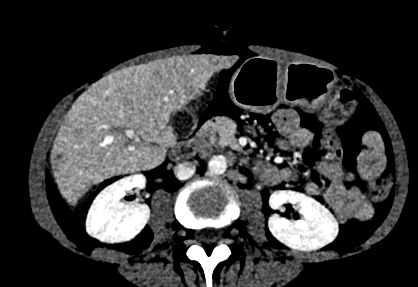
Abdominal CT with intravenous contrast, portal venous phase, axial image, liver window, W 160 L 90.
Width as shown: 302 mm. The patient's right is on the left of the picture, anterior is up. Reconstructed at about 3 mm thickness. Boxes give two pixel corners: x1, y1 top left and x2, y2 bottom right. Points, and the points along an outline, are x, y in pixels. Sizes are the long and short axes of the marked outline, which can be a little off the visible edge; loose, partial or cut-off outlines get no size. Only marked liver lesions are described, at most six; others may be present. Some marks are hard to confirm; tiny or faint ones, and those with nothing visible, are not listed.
Hypoattenuating lesion in the right lobe. This slice passes near its lower end. It lies at (58, 157).